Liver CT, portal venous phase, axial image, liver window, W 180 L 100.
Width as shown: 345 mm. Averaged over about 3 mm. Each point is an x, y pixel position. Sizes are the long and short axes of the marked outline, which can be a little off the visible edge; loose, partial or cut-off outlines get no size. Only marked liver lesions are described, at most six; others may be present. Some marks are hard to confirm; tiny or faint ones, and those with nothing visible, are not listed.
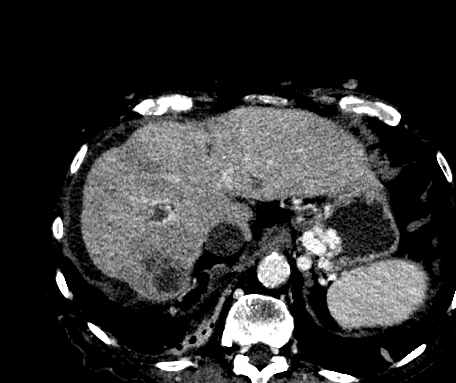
- Findings: This slice shows an oval hypoattenuating, poorly enhancing mass lesion in the right liver lobe, toward the back. This slice passes near its lower end.
- Appearance: It is hypoattenuating to the liver parenchyma by about 35 HU (55 versus 90 HU).
- Position: (168, 276).
- Impression: Oval hypoattenuating, poorly enhancing mass lesion in the right liver lobe on this slice.